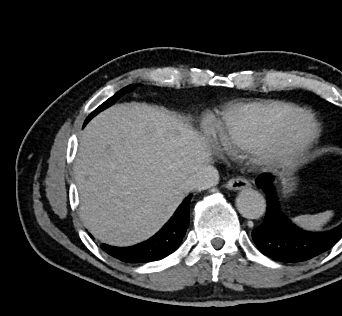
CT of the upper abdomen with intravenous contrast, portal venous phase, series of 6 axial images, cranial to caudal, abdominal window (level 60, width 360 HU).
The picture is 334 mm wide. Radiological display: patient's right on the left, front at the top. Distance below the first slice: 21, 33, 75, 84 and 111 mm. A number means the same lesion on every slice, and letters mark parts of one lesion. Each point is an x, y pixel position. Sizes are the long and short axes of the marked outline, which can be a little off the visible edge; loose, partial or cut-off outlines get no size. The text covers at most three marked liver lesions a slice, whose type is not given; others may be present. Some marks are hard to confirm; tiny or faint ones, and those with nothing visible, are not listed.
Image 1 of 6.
Three focal liver lesions are marked on this slice. (1) Hypoattenuating lesion, in the liver, at (174, 132). This slice passes near its upper end. (2) 8 mm hypoattenuating lesion in the right lobe, at (108, 149). (3) 6 mm hypoattenuating lesion in the right lobe, at (86, 177). At this size, lesions 2 and 3 are too small to characterize. Lesion 1 is hypoattenuating to the liver parenchyma by about 20 HU (80 versus 100 HU).
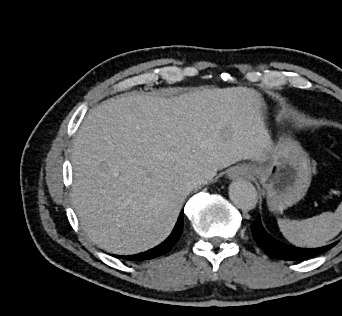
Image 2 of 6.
At least three marked liver lesions are seen on this slice. (4) 17 by 14 mm rounded hypoattenuating lesion in the left hepatic lobe, at (225, 133). (5) 11 by 9 mm hypoattenuating lesion in the right liver lobe, at (103, 166). (6) Hypoattenuating lesion, 4 mm, in the right hepatic lobe, at (149, 174). Lesion 6 is too small to characterize. Lesion 4's attenuation is about 75 HU; the adjacent liver is about 95 HU.
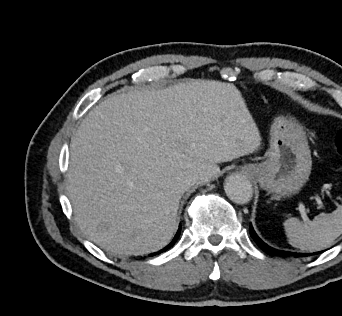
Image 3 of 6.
(7) This slice shows a hypoattenuating focal lesion in the right hepatic lobe, about 13 by 10 mm. It is hypoattenuating to the liver parenchyma by about 20 HU (65 versus 85 HU). Location on the image: (102, 226).
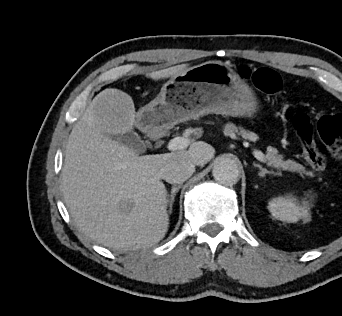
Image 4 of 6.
This slice shows two marked liver lesions. (8) Mildly hypoattenuating lesion, 42 by 38 mm, mostly in the right hepatic lobe, abutting the liver capsule, at (114, 111). (9) Hypoattenuating focal lesion, in the right hepatic lobe, at (125, 206). This slice passes near its upper end. Lesion 8 measures about 65 HU against about 75 HU in the liver around it.
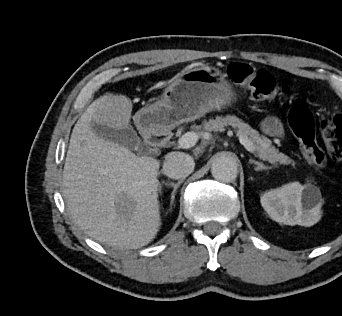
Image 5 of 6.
Three marked liver lesions are seen on this slice. (8) Hypoattenuating mass lesion, 38 by 32 mm, in the right liver lobe, at (113, 111). (9) 30 by 23 mm hypoattenuating mass in the right liver lobe, at (125, 206). (10) Hypoattenuating lesion, 7 mm, in the right lobe, at (83, 143). At this size, lesion 10 is too small to characterize. Lesion 8's attenuation is about 65 HU; the adjacent liver is about 85 HU.
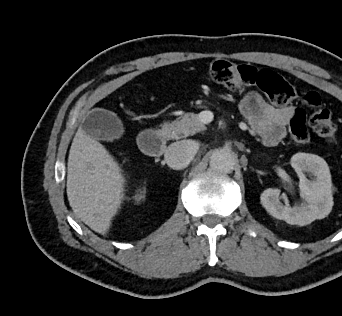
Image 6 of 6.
(11) Hypoattenuating lesion in the right hepatic lobe, about 6 mm. At this size it is too small to characterize. Position: (89, 166).
Conclusion: The scan holds more than 15 marked liver lesions in both lobes. The largest by volume has a longest axial diameter of 42 mm over all slices, spans 30 mm from top to bottom and holds about 23 mL.